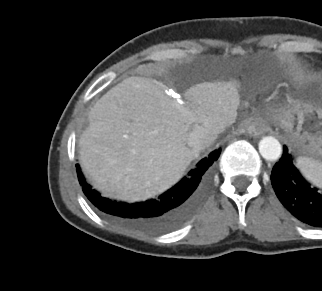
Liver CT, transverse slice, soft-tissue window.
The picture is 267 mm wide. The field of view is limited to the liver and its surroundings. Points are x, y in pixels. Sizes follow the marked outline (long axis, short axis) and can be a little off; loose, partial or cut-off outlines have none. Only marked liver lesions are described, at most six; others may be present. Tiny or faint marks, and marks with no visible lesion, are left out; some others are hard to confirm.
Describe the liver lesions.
This slice shows a hypoattenuating lesion in the right hepatic lobe.
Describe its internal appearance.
Its attenuation is about 50 HU; the adjacent liver is about 105 HU.
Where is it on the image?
Location on the image: (84, 123).